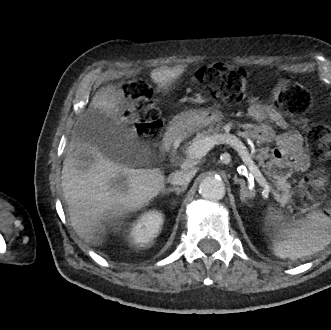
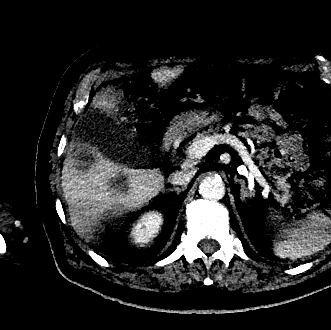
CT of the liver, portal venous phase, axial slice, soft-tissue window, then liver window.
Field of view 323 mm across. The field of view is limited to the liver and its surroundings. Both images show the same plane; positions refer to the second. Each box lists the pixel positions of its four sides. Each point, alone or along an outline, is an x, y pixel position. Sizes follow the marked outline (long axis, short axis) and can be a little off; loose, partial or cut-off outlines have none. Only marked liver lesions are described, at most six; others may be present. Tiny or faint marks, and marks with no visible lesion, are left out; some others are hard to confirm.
- Findings: Two focal liver lesions are marked on this slice. (1) Rounded poorly enhancing, hypoattenuating lesion, 2.8 x 2.6 cm, in the right lobe, within left=69, top=145, right=97, bottom=170. (2) 2.4 x 2.3 cm hypoattenuating, poorly enhancing lesion in the right lobe, within left=107, top=172, right=129, bottom=195.
- Appearance: Lesion 1 measures about 40 HU against about 80 HU in the liver around it.
- Impression: Two liver lesions in the right lobe, the largest 2.8 cm on this slice.